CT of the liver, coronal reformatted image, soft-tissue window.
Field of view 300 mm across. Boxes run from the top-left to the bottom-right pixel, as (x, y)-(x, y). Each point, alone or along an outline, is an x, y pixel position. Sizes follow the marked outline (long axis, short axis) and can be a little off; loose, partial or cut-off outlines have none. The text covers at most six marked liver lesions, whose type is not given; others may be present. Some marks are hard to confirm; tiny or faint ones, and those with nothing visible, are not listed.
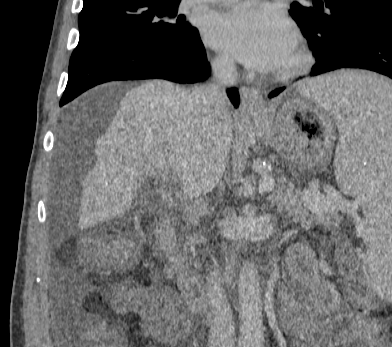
No marked lesion here.